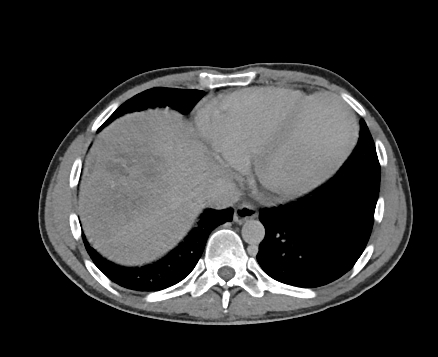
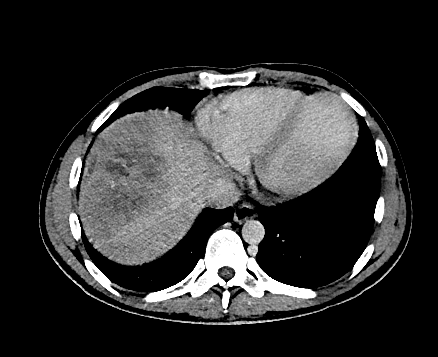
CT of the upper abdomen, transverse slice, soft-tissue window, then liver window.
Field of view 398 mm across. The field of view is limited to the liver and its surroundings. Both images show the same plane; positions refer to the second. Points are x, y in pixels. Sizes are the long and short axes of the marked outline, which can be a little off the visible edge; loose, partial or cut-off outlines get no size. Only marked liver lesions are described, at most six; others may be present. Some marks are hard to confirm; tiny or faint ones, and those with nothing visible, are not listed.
{"findings": "This slice shows a large mildly hypoattenuating lesion mostly in the right hepatic lobe.", "appearance": "Its attenuation is about 55 HU; the adjacent liver is about 70 HU.", "position": "(127, 176).", "impression": "Large mildly hypoattenuating lesion mostly in the right hepatic lobe."}